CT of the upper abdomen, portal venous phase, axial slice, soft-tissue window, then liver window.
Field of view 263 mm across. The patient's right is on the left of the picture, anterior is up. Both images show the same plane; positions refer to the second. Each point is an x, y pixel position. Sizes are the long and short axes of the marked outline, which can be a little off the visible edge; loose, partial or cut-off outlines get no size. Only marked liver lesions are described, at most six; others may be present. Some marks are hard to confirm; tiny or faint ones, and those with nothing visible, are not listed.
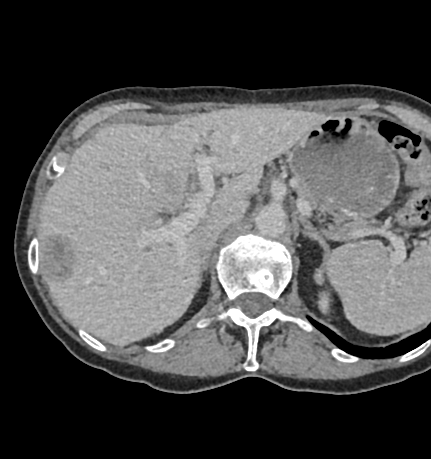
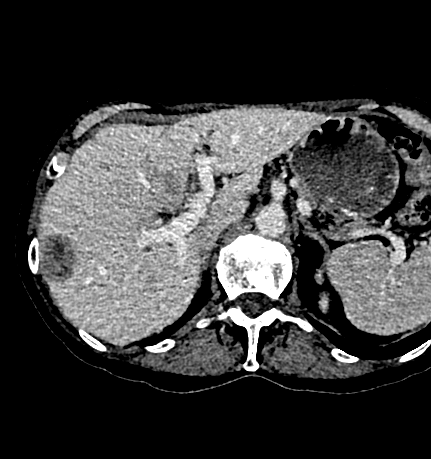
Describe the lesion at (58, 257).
Hypoattenuating, poorly enhancing focal lesion in the right lobe, about 28 x 22 mm. Its attenuation is about 60 HU; the adjacent liver is about 100 HU.
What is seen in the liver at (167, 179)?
Hypoattenuating lesion in the liver. This slice passes near its upper end. It is hypoattenuating to the liver parenchyma by about 20 HU (75 versus 95 HU).